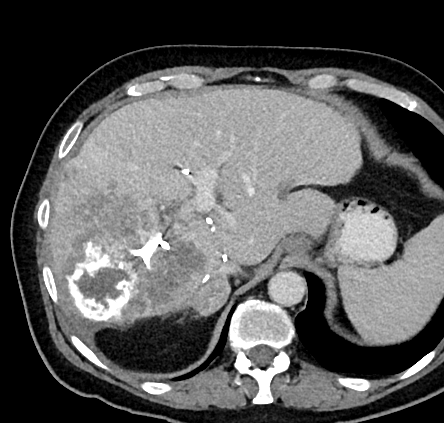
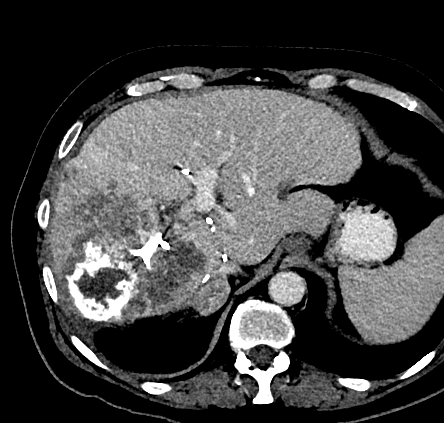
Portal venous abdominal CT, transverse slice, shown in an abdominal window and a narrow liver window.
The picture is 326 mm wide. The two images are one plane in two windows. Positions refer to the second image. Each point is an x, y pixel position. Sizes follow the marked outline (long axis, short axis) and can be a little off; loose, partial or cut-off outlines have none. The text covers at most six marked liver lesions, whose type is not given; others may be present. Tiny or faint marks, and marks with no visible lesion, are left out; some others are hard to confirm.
This slice shows at least two marked liver lesions. (1) Large heterogeneous lesion mostly in the right hepatic lobe, abutting the liver capsule, at (125, 268). (2) Hypoattenuating lesion in the right liver lobe, at (70, 173). A markedly hyperattenuating focus of over 1000 HU lies within lesion 1.